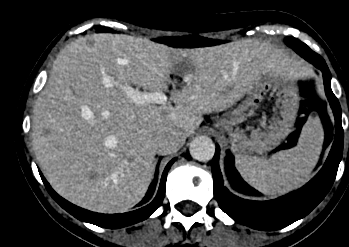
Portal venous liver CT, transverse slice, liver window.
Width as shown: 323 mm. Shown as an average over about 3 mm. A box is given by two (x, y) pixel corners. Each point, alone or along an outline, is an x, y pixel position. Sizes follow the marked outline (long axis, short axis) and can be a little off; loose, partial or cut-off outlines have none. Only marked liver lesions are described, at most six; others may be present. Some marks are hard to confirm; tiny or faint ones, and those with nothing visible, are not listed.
Description: This slice shows at least four marked liver lesions. (1) Rounded hypoattenuating focal lesion, 2.3 x 1.9 cm, in the left hepatic lobe, outline (184, 57) (189, 58) (192, 61) (195, 67) (195, 70) (193, 73) (184, 76) (175, 75) (172, 72) (172, 63) (175, 59). (2) 0.8 cm hypoattenuating lesion in the right hepatic lobe, outline (45, 128) (49, 129) (50, 131) (46, 135) (43, 133) (43, 129). (3) Hypoattenuating lesion, 0.7 cm, in the right hepatic lobe, toward the back, outline (92, 172) (95, 174) (95, 177) (93, 179) (91, 179) (89, 177) (89, 174). (4) Hypoattenuating lesion, 0.6 cm, in the liver, outline (88, 40) (91, 40) (93, 43) (91, 45) (88, 44) (87, 42). At this size, lesion 4 is too small to characterize. Lesion 1 is hypoattenuating to the liver parenchyma by about 30 HU (75 versus 105 HU).
IMPRESSION: Multiple liver lesions in both lobes, up to 2.3 cm here. All are hypoattenuating to the liver.